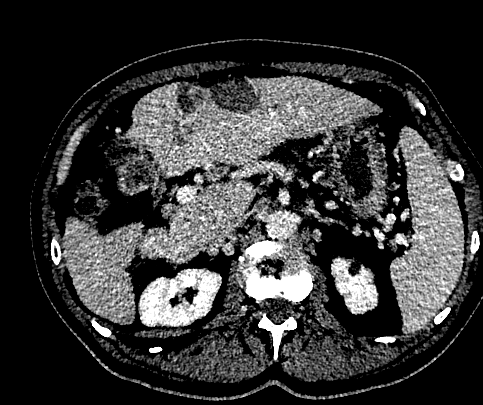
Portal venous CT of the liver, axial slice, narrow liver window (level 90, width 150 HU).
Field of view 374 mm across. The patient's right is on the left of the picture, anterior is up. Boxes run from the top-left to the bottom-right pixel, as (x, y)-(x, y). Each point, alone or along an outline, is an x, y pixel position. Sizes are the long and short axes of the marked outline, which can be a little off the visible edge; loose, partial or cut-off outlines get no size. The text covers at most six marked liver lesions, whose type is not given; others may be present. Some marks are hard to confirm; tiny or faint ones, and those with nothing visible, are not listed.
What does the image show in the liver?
A lobulated hypoattenuating, poorly enhancing lesion is seen mostly in the left hepatic lobe, abutting the liver capsule; it measures about 62 by 27 mm overall on this slice.
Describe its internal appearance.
It is hypoattenuating to the liver parenchyma by about 50 HU (50 versus 100 HU). It may consist of adjoining lesions.
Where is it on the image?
Its bounding box is (177, 77)-(255, 112).